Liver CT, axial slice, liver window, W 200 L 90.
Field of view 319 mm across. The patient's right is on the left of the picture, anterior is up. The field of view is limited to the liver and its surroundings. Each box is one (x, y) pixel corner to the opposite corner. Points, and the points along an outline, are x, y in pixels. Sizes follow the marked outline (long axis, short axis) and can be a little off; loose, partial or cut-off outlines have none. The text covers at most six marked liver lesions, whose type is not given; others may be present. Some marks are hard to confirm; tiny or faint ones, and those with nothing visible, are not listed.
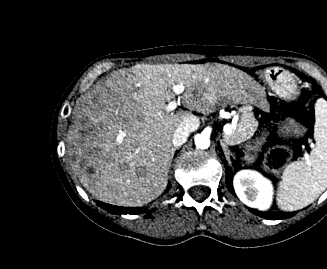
FINDINGS: This slice shows at least five marked areas, which belong to at least four liver lesions. (1a) Large lobulated slightly hypoattenuating part, in the right hepatic lobe, at (107, 103). (1b) Large hypoattenuating part in the right hepatic lobe, at (87, 156). (2) Hypoattenuating lesion, in the liver, at (197, 98). (3) Rounded hypoattenuating lesion, 1.2 x 1.0 cm, in the right liver lobe, posteriorly, outline 137,167 144,167 146,170 145,175 137,176 135,173 135,169. (4) 1.0 x 0.8 cm hypoattenuating focal lesion in the right lobe, toward the back, outline 124,163 127,164 128,168 125,170 122,170 120,169 119,166. Part 1a measures about 90 HU against about 100 HU in the liver around it. It could be a cluster of lesions or two adjacent lesions that have merged.
Summary: Multiple liver lesions. All are hypoattenuating to the liver.